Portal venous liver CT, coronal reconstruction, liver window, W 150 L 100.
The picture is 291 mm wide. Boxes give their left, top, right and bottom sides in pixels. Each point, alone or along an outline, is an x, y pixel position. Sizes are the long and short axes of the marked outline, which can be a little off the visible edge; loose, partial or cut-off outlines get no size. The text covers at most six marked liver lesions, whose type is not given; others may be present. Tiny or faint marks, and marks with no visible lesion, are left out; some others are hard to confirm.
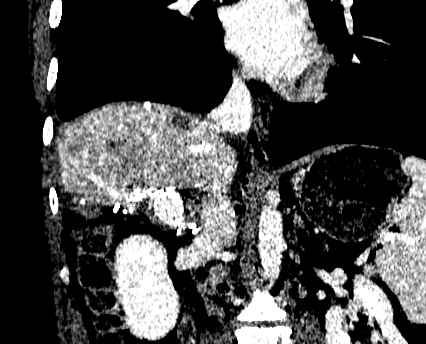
Description: Two marked liver lesions are seen on this plane. (1) 18 x 14 mm hypoattenuating lesion in the right lobe, within left=167, top=113, right=190, bottom=132. (2) Hypoattenuating lesion in the right liver lobe, at (113, 145). This plane passes near its edge. Lesion 1 is hypoattenuating to the liver parenchyma by about 50 HU (70 versus 120 HU).
Summary: Two liver lesions in the right lobe on this plane.